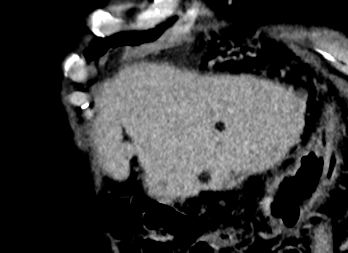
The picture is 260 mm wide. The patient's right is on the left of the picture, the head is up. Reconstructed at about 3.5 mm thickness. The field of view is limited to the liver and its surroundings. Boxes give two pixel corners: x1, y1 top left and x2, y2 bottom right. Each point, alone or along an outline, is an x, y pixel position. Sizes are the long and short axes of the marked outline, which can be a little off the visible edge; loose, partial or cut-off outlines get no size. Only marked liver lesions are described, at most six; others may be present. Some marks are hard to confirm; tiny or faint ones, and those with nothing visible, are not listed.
Portal venous abdominal CT, coronal reformatted image, narrow liver window (level 80, width 160 HU).
Description: Two focal liver lesions are marked on this plane. (1) Round hypoattenuating focal lesion, 1.1 x 1.0 cm, in the left liver lobe, within x1=197 y1=171 x2=210 y2=183. (2) Hypoattenuating lesion, 0.8 cm, in the left lobe, within x1=215 y1=122 x2=224 y2=131. Lesion 2 is too small to characterize. Lesion 1's attenuation is about 25 HU; the adjacent liver is about 95 HU. It is well circumscribed.
Conclusion: Multiple liver lesions in the left lobe, up to 1.1 cm here.